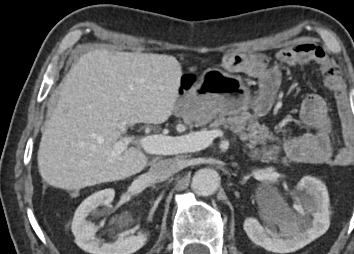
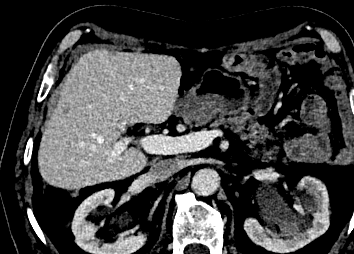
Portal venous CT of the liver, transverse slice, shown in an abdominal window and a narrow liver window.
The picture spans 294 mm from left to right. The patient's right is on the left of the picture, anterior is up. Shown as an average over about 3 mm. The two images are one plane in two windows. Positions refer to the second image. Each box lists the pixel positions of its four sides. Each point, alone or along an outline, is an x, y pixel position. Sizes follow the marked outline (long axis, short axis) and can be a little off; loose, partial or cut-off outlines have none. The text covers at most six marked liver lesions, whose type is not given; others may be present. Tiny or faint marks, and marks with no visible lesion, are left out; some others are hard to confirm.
A hypoattenuating lesion is seen in the right liver lobe; it measures about 4 mm on this slice. At this size it is too small to characterize. Position: left=64, top=108, right=67, bottom=112.